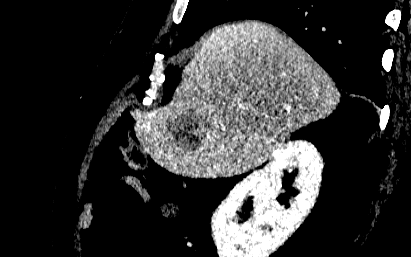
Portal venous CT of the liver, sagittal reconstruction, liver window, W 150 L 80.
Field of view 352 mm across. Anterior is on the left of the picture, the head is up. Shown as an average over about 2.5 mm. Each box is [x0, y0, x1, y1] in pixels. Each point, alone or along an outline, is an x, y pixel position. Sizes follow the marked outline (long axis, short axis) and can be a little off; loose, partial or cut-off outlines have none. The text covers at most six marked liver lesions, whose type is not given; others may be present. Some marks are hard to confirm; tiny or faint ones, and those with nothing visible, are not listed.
{"findings": "A hypoattenuating mass lesion is seen in the right lobe; it measures about 39 x 37 mm on this plane.", "appearance": "It is hypoattenuating to the liver parenchyma by about 35 HU (60 versus 95 HU). It enhances only in part, measuring from about 25 to 90 HU.", "position": "It lies within [166, 109, 209, 150].", "impression": "Hypoattenuating mass lesion in the right lobe, up to 3.9 cm here."}